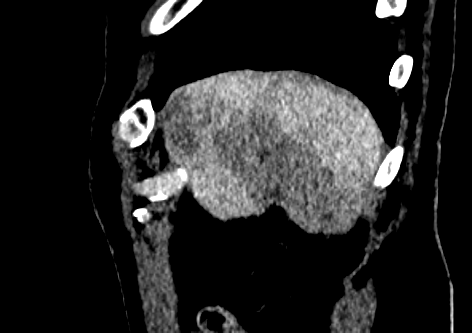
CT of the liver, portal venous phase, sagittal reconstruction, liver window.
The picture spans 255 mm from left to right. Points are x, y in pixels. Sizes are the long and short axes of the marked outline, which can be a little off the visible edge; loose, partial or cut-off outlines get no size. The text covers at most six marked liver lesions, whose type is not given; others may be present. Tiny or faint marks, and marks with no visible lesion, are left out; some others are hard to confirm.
Description: This plane shows a large hypoattenuating mass in the right liver lobe, subcapsular. It is hypoattenuating to the liver parenchyma by about 30 HU (65 versus 95 HU). It could be a cluster of lesions or two adjacent lesions that have merged. Location on the image: (271, 168).
Summary: Large hypoattenuating mass in the right liver lobe.